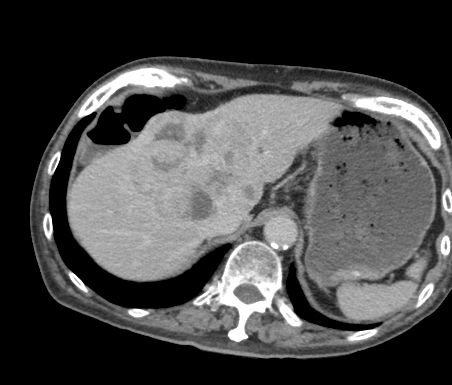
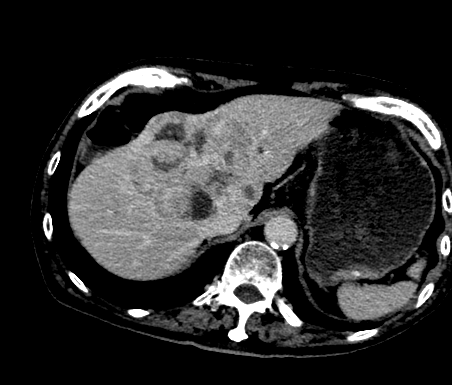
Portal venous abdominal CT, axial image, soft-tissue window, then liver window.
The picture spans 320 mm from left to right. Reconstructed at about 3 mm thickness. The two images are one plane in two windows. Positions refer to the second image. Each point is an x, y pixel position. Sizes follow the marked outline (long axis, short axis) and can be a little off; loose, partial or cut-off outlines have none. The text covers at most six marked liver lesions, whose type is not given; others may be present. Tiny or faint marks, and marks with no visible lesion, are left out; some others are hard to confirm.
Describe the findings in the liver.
Two focal liver lesions are marked on this slice. (1) Large heterogeneously enhancing mass lesion in the liver, at (189, 162). (2) 1.0 x 0.8 cm hypoattenuating, poorly enhancing lesion in the liver, at (248, 191).
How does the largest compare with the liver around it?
Lesion 1 is partially enhancing, ranging from about 30 to 120 HU.